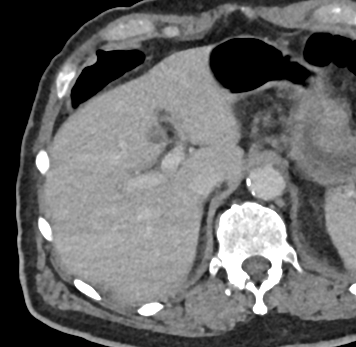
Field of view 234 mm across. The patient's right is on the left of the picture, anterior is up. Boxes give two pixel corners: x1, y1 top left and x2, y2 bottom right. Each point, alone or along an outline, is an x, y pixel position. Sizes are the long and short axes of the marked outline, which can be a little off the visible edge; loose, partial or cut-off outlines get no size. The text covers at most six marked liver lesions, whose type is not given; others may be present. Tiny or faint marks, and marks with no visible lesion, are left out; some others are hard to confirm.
Portal venous CT of the liver, axial image, soft-tissue window.
- Findings: There is a hypoattenuating, poorly enhancing lesion in the right lobe, subcapsular, measuring about 1.4 x 1.1 cm.
- Appearance: It measures about 45 HU against about 95 HU in the liver around it.
- Position: x1=147 y1=127 x2=166 y2=143.
- Impression: Hypoattenuating, poorly enhancing lesion in the right lobe, up to 1.4 cm here.